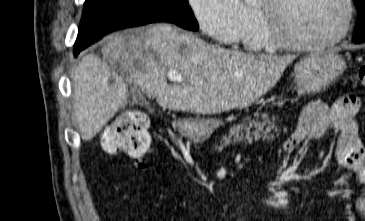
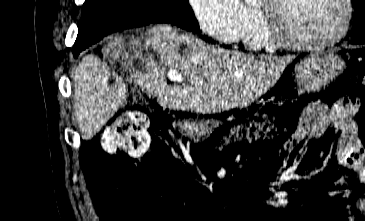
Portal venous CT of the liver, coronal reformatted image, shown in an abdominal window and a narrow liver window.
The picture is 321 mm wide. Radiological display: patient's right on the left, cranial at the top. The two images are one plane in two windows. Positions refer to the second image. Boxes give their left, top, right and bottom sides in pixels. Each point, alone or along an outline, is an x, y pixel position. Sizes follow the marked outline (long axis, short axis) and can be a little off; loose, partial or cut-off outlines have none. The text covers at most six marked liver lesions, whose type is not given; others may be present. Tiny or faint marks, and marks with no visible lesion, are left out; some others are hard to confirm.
{"findings": "Two focal liver lesions are marked on this plane. (1) Poorly enhancing, hypoattenuating lesion in the right liver lobe, abutting the liver capsule, at (134, 52). (2) Hypoattenuating lesion, 1.2 x 1.0 cm, in the liver, outline (182, 43) (186, 43) (189, 46) (189, 49) (186, 53) (179, 53) (177, 51) (177, 46).", "appearance": "Lesion 1 is hypoattenuating to the liver parenchyma by about 30 HU (60 versus 90 HU).", "impression": "Two liver lesions on this plane."}